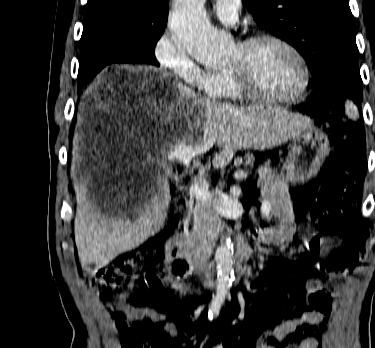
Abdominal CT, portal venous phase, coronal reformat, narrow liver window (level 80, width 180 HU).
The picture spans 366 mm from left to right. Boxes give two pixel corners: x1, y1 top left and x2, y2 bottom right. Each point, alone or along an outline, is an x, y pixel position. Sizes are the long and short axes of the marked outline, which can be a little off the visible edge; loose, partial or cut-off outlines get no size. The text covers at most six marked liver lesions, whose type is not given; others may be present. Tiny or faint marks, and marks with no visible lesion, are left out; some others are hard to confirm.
On this image: A large poorly enhancing, hypoattenuating mass lesion is seen mostly in the right hepatic lobe, subcapsular. It measures about 35 HU against about 90 HU in the liver around it. It lies at (134, 115).
Impression: Large poorly enhancing, hypoattenuating mass lesion mostly in the right hepatic lobe.